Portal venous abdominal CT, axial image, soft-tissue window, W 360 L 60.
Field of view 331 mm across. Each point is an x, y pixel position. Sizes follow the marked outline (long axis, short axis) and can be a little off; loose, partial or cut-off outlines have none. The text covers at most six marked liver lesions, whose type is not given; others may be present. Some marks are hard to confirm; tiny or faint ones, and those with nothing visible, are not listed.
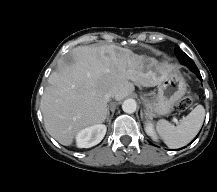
- Findings: This slice shows three marked areas, which belong to two liver lesions. (1a) Large hypoattenuating part, in the left liver lobe, at (142, 64). (1b) Round poorly enhancing, hypoattenuating part, 2.0 x 1.8 cm, mainly in the right lobe, at (68, 59). (2) Hypoattenuating lesion, 0.9 x 0.7 cm, in the left hepatic lobe, at (106, 54). At this size, lesion 2 is too small to characterize.
- Appearance: Part 1a measures about 85 HU against about 105 HU in the liver around it. It may consist of adjoining lesions.
- Impression: Multiple liver lesions in both lobes. All are hypoattenuating to the liver.